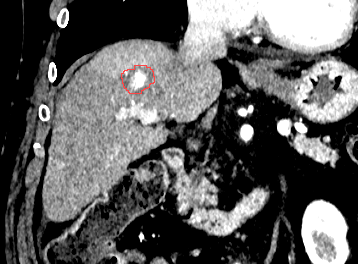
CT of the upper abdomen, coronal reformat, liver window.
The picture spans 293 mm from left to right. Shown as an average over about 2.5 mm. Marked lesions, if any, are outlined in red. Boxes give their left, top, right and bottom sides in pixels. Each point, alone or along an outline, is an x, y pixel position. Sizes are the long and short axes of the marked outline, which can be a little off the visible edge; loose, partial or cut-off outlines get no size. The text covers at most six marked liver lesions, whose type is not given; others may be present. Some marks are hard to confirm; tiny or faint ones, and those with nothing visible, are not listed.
There is a heterogeneous focal lesion in the right hepatic lobe, measuring about 2.6 x 2.2 cm.